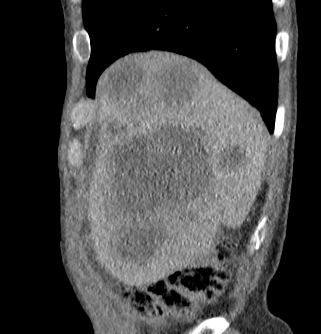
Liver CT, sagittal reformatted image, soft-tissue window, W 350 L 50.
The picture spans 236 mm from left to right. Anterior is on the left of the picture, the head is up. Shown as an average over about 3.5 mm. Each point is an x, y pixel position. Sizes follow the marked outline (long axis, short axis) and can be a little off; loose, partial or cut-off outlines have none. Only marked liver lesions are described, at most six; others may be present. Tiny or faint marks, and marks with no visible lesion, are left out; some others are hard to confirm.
- Findings: One marked liver lesion appears as four separate parts on this plane. (1a) Hypoattenuating part, 114 x 93 mm, in the right lobe, at (149, 176). (1b) Hypoattenuating part, in the right hepatic lobe, abutting the liver capsule, at (124, 83). (1c) Round hypoattenuating part, 32 x 31 mm, in the right liver lobe, at (178, 83). (1d) Round hypoattenuating part, 23 x 19 mm, in the right hepatic lobe, posteriorly, at (233, 157).
- Appearance: Part 1a's attenuation is about 35 HU; the adjacent liver is about 80 HU.